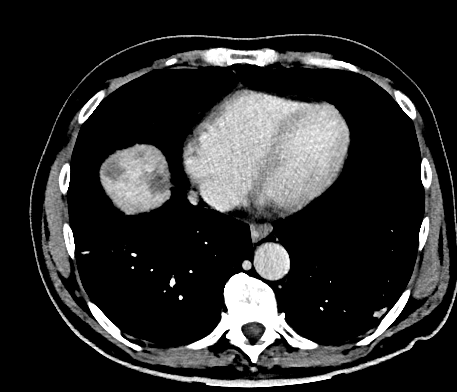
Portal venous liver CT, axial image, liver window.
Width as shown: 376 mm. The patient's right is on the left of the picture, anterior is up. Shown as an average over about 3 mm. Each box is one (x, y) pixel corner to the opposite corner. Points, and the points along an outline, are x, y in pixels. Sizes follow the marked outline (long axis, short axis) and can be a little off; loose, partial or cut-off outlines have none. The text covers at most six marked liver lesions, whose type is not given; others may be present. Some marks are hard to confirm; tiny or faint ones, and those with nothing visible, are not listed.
Description: One marked liver lesion appears as at least two separate parts on this slice. (1a) Hypoattenuating part in the right liver lobe, at (120, 170). It is larger on the slices below. (1b) Hypoattenuating, poorly enhancing part mainly in the right lobe, at (156, 181). It is larger on the slices below. Part 1a's attenuation is about 70 HU; the adjacent liver is about 95 HU.